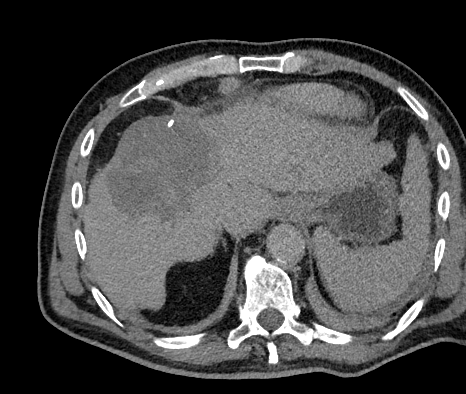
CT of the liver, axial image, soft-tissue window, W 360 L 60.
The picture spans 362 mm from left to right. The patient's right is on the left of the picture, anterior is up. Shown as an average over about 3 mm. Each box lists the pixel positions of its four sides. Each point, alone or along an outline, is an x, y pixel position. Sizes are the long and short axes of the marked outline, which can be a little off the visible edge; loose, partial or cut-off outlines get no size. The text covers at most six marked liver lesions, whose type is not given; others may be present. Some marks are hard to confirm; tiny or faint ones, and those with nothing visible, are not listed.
FINDINGS: This slice shows a hypoattenuating mass lesion mainly in the right lobe, about 93 by 72 mm. It measures about 45 HU against about 70 HU in the liver around it. It contains markedly hyperattenuating material (over 500 HU) at (169, 125). Location on the image: left=107, top=116, right=215, bottom=220.
IMPRESSION: Hypoattenuating mass lesion mainly in the right lobe, 9.3 cm on this slice.